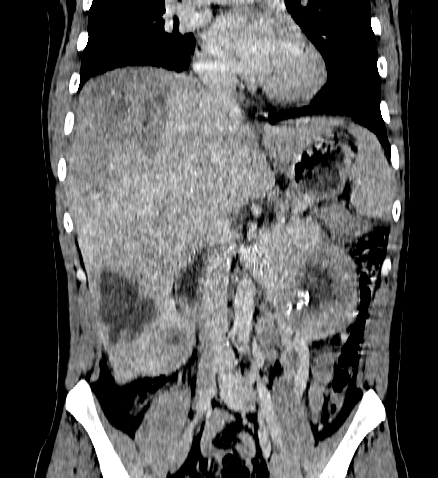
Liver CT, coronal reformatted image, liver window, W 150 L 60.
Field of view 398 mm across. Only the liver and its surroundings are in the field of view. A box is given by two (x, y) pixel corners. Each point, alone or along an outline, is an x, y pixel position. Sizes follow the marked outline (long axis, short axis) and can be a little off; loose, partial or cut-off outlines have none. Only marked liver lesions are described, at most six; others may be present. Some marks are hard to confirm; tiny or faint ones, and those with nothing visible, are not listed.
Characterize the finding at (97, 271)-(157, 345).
Hypoattenuating mass lesion in the right liver lobe, about 6.8 x 5.5 cm. Its attenuation is about 30 HU; the adjacent liver is about 70 HU.
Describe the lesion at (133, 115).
Large lobulated mildly hypoattenuating mass lesion in the right hepatic lobe. It measures about 60 HU against about 75 HU in the liver around it. It may consist of adjoining lesions.
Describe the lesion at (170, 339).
Hypoattenuating lesion in the right liver lobe. This plane passes near its edge. It measures about 50 HU against about 70 HU in the liver around it.